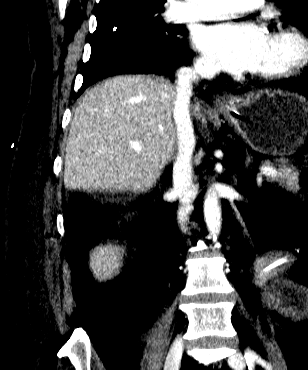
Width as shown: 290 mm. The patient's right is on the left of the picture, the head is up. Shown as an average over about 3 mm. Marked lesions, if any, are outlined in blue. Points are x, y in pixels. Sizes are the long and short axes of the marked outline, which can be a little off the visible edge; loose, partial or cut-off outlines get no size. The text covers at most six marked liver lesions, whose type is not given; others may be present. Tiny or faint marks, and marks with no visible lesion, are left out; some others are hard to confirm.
CT abdomen, portal venous phase, coronal reformatted image, liver window, W 150 L 80.
- Findings: No focal liver lesion is marked on this plane. Liver attenuation is about 105 HU.